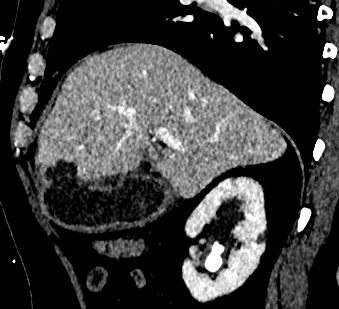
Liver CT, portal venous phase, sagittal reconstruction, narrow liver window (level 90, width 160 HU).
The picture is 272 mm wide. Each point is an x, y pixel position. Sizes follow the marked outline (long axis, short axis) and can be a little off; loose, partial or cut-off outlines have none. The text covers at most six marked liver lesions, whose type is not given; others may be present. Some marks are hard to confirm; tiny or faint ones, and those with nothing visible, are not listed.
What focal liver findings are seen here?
This plane shows a hypoattenuating lesion in the liver.
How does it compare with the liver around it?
It is hypoattenuating to the liver parenchyma by about 80 HU (20 versus 100 HU). It is partially enhancing, ranging from about 10 to 80 HU.
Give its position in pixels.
It lies at (64, 175).